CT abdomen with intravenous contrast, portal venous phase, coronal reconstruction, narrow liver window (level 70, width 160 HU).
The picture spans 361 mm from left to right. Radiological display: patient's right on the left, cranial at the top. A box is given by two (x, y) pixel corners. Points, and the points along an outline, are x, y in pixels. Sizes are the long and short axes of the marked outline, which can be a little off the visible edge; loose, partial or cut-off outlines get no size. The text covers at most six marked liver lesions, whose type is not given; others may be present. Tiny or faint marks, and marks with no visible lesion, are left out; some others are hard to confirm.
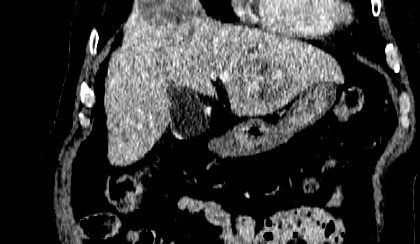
This plane shows two marked liver lesions. (1) Mass with heterogeneous contrast enhancement, 52 by 45 mm, in the left lobe, within (233, 54)-(291, 108). (2) Hypoattenuating lesion, in the liver, at (158, 13). Lesion 1's values run from about 40 to 105 HU.